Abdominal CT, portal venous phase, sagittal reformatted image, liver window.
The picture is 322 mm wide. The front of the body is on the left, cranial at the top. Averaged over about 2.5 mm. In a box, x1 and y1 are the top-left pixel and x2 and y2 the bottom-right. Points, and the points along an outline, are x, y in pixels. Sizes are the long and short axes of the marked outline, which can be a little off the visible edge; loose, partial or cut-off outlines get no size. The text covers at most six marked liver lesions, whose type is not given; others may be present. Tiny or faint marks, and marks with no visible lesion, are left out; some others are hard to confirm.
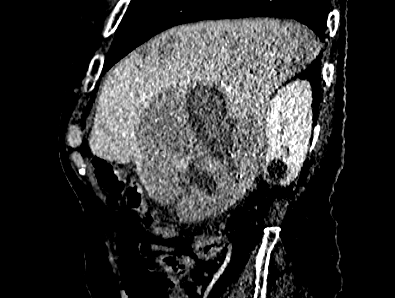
- Findings: Three focal liver lesions are marked on this plane. (1) Large hypoattenuating lesion in the right liver lobe, at (195, 159). (2) Hypoattenuating lesion, 20 by 10 mm, in the right lobe, outline 170,34 173,34 176,37 176,40 174,43 170,45 169,53 167,55 162,55 159,52 159,48 166,42 166,39. (3) 9 mm hypoattenuating lesion in the right liver lobe, anteriorly, outline 142,47 147,47 149,49 149,52 145,57 142,57 139,53 139,50.
- Appearance: Lesion 1 is hypoattenuating to the liver parenchyma by about 30 HU (80 versus 110 HU). It enhances only in part, measuring from about 35 to 105 HU.
- Impression: Multiple liver lesions in the right lobe. All are hypoattenuating to the liver.